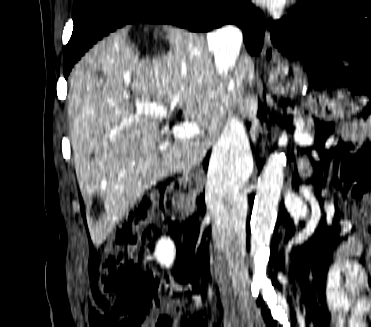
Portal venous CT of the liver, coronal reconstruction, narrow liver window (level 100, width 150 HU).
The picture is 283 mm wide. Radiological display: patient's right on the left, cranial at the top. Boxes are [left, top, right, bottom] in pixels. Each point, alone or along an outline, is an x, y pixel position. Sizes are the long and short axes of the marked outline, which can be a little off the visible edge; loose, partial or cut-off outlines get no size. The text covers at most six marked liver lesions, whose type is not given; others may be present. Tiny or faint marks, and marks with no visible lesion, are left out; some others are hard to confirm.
Findings: Five marked liver lesions are seen on this plane. (1) Hypoattenuating, poorly enhancing mass lesion, 3.6 x 2.9 cm, in the right lobe, subcapsular, outline 132,24 158,24 159,28 164,28 170,43 170,50 167,51 167,54 162,54 161,58 152,58 151,62 149,58 139,58 137,51 134,50 134,47 131,46 127,38 128,28 131,28. (2) 2.0 x 1.4 cm ovoid hypoattenuating, poorly enhancing lesion in the right hepatic lobe, outline 91,197 102,197 104,212 103,216 100,217 100,220 90,220 90,217 88,216 87,205 88,201 91,200. (3) Hypoattenuating lesion in the liver, at (250, 90). (4) 0.6 cm hypoattenuating lesion in the right liver lobe, within [96, 71, 102, 78]. (5) 0.4 cm hypoattenuating focal lesion in the right lobe, outline 90,154 93,154 93,157 90,157. Lesions 4 and 5 are too small to characterize. Lesion 1 measures about 45 HU against about 120 HU in the liver around it.
IMPRESSION: Five liver lesions, the largest 3.6 cm on this plane. All are hypoattenuating to the liver.